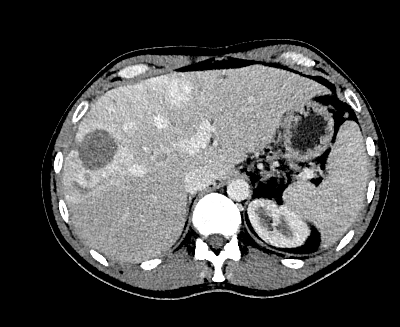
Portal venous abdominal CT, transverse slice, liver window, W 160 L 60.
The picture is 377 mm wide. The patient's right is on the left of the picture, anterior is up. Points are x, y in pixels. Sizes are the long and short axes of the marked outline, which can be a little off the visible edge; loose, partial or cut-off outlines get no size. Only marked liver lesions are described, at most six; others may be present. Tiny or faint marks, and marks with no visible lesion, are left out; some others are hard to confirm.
This slice shows at least three marked liver lesions. (1) 40 x 35 mm round poorly enhancing, hypoattenuating mass lesion in the right hepatic lobe, at (97, 149). (2) Hypoattenuating focal lesion, 14 x 7 mm, in the right hepatic lobe, at (83, 189). (3) Hypoattenuating focal lesion, 4 mm, in the left liver lobe, at (224, 76). At this size, lesion 3 is too small to characterize. Lesion 1 is hypoattenuating to the liver parenchyma by about 40 HU (55 versus 95 HU).